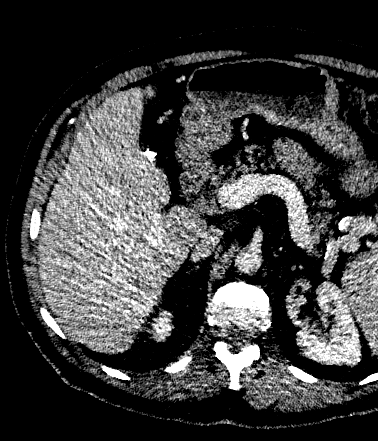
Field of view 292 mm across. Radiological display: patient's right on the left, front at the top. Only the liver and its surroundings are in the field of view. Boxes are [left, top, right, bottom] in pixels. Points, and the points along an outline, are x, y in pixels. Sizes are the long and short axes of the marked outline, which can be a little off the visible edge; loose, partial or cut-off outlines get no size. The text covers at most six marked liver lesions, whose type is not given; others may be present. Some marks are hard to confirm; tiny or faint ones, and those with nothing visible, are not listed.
Portal venous liver CT, transverse slice, narrow liver window (level 80, width 180 HU).
Description: Hypoattenuating lesion in the right hepatic lobe, posteriorly. This slice passes near its upper end. Location on the image: (137, 283).
Impression: Hypoattenuating lesion in the right hepatic lobe.